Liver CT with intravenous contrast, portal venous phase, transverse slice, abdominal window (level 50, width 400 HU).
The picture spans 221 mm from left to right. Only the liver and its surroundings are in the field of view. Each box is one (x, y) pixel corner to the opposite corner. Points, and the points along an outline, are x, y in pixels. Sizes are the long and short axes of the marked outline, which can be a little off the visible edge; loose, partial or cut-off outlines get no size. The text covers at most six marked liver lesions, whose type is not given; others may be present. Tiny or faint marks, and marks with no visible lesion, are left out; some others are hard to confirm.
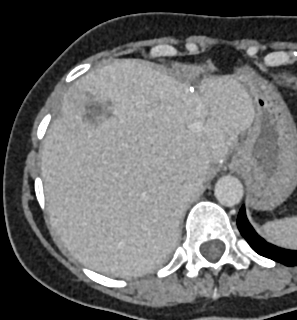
Findings: Hypoattenuating mass lesion in the right liver lobe, toward the front. This slice passes near its upper end. It is hypoattenuating to the liver parenchyma by about 50 HU (60 versus 110 HU). It is partially enhancing, ranging from about 25 to 95 HU. Position: (94, 111).
Conclusion: Hypoattenuating mass lesion in the right liver lobe.